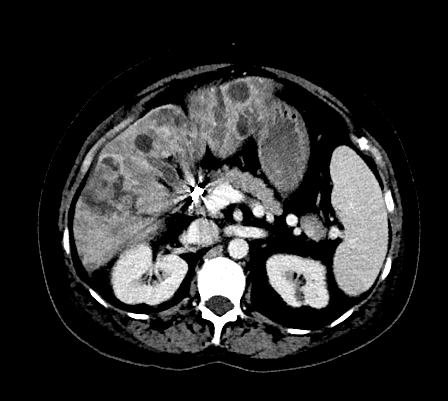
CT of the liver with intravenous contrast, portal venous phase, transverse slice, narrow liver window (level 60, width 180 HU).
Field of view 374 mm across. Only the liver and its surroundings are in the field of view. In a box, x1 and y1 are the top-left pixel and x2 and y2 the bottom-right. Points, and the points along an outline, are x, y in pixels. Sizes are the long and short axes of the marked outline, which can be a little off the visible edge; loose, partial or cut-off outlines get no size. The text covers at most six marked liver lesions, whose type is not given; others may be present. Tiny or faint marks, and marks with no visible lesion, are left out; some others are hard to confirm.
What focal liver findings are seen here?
This slice shows at least four marked areas, which belong to at least two liver lesions. (1a) Large hypoattenuating part, mostly in the left hepatic lobe, at (191, 144). (2) 52 x 43 mm hypoattenuating mass in the right lobe, subcapsular, within x1=81 y1=157 x2=138 y2=217. (1b) Hypoattenuating part, in the left lobe, at (278, 126). (1c) 20 x 17 mm rounded hypoattenuating part in the liver, within x1=134 y1=131 x2=154 y2=152.
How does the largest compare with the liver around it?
Part 1a's attenuation is about 45 HU; the adjacent liver is about 70 HU. It enhances only in part, measuring from about 20 to 80 HU. Its outline is notched, as when neighboring lesions touch.